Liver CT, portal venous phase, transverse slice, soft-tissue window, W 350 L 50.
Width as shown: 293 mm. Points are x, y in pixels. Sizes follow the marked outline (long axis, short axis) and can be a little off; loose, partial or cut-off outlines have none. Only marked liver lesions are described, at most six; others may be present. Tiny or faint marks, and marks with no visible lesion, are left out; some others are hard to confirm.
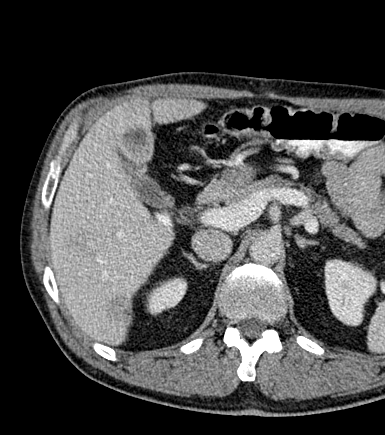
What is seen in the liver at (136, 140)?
Round poorly enhancing, hypoattenuating lesion mostly in the right hepatic lobe, about 2.0 x 2.0 cm. It is hypoattenuating to the liver parenchyma by about 65 HU (40 versus 105 HU).
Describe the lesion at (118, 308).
Rounded hypoattenuating lesion in the right lobe, posteriorly, about 2.1 x 2.0 cm. It is hypoattenuating to the liver parenchyma by about 30 HU (80 versus 110 HU).
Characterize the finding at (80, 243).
Hypoattenuating lesion in the right liver lobe. It is larger on the slices above. It measures about 85 HU against about 110 HU in the liver around it.